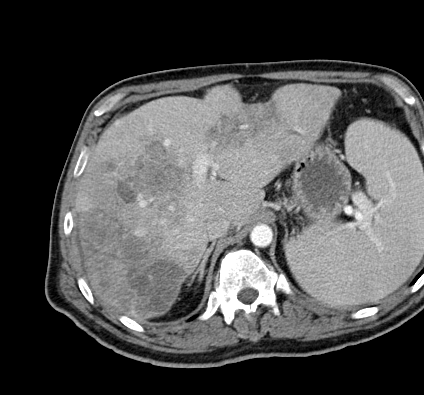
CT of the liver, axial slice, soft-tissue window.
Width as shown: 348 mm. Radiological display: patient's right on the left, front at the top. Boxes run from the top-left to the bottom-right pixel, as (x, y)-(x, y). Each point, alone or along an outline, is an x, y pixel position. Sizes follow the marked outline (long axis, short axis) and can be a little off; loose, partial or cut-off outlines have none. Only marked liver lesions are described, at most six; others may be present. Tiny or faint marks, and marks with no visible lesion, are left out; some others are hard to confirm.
Findings: One marked liver lesion appears as four separate parts on this slice. (1a) Large hypoattenuating part, in the right lobe, at (152, 282). (1b) Large hypoattenuating part mostly in the right hepatic lobe, at (156, 173). (1c) Hypoattenuating part, 62 x 29 mm, in the left hepatic lobe, abutting the liver capsule, within (208, 101)-(281, 146). (1d) 11 x 8 mm hypoattenuating part in the right liver lobe, within (103, 162)-(115, 171). Part 1a is hypoattenuating to the liver parenchyma by about 35 HU (50 versus 85 HU). Its outline is notched, as when neighboring lesions touch.